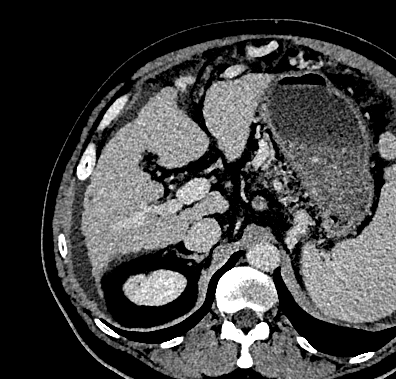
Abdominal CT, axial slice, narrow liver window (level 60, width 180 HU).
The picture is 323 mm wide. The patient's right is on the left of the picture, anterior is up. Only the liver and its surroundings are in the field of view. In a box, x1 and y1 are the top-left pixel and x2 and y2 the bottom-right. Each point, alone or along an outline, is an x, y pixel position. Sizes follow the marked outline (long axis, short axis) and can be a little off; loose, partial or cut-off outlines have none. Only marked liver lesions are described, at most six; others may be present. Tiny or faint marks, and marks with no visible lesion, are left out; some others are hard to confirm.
Description: Hypoattenuating focal lesion in the liver, about 5 mm. It is too small to characterize. It lies within x1=88 y1=196 x2=92 y2=200.
IMPRESSION: Hypoattenuating focal lesion in the liver, 5 mm on this slice.